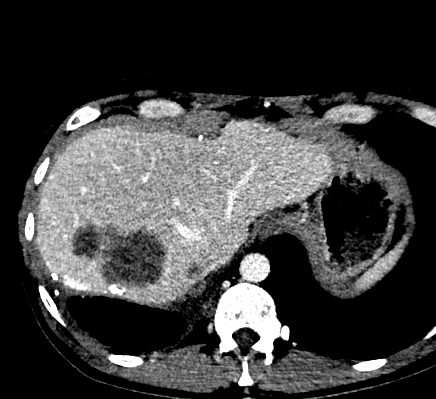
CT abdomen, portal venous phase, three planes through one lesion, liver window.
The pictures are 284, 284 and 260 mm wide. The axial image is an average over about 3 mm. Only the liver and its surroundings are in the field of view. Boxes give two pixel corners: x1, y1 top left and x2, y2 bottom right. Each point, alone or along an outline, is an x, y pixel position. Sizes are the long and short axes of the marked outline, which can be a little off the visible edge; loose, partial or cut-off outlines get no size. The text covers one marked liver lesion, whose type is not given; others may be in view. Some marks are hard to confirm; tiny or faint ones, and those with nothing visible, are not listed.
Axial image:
A hypoattenuating mass lesion is seen in the right lobe; it measures about 62 x 41 mm on this slice. It is hypoattenuating to the liver parenchyma by about 65 HU (50 versus 115 HU). It is partially enhancing, ranging from about 30 to 90 HU. It is well circumscribed. Location on the image: x1=73 y1=225 x2=164 y2=287.
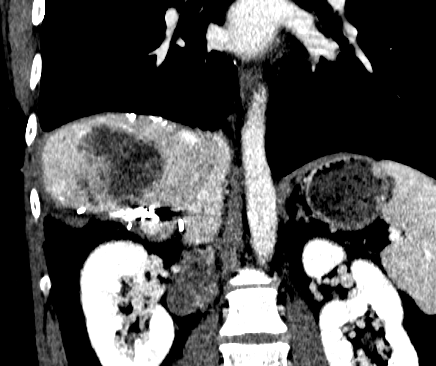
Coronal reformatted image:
Location on the image: (125, 167).
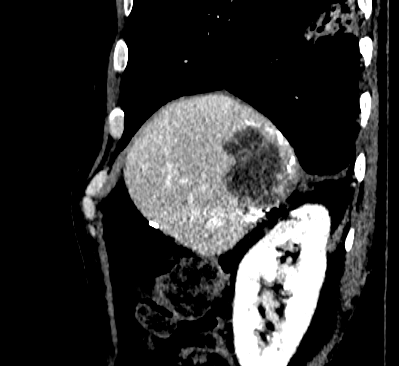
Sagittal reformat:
54 x 43 mm. Its bounding box is x1=223 y1=127 x2=287 y2=206.
Summary: Hypoattenuating mass lesion in the right lobe.